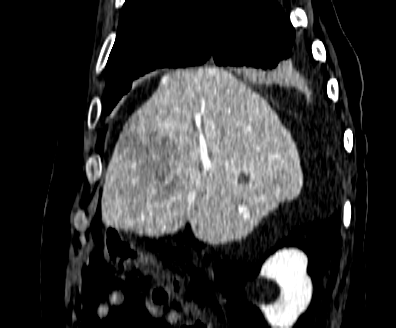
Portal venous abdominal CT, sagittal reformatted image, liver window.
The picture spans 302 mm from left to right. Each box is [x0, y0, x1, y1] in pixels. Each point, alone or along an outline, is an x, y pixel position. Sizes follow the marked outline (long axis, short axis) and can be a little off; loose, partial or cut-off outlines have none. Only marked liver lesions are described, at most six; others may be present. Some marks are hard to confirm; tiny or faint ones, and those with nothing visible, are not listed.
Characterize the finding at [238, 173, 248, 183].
Round hypoattenuating lesion in the right liver lobe, about 1.0 x 0.9 cm. It is hypoattenuating to the liver parenchyma by about 65 HU (70 versus 135 HU). It is well defined.
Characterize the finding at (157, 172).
Large hypoattenuating lesion in the right lobe. Its attenuation is about 105 HU; the adjacent liver is about 125 HU.